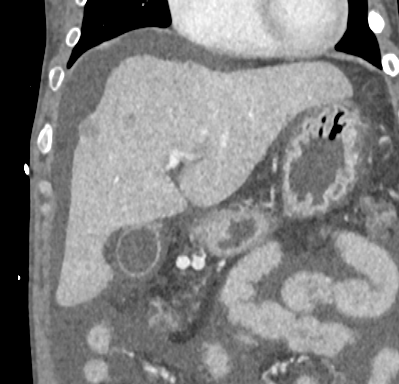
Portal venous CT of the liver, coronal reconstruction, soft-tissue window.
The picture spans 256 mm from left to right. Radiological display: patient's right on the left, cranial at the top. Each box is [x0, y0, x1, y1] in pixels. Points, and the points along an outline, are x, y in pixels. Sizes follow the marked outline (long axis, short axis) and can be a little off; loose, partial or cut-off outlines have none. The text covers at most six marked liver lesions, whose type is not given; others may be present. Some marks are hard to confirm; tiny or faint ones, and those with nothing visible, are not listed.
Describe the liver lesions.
Two focal liver lesions are marked on this plane. (1) Round hypoattenuating lesion, 12 by 12 mm, in the right liver lobe, within [82, 121, 99, 138]. (2) 9 mm hypoattenuating lesion in the liver, within [123, 114, 134, 127]. At this size, lesion 2 is too small to characterize.
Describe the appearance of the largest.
Lesion 1 measures about 75 HU against about 120 HU in the liver around it.